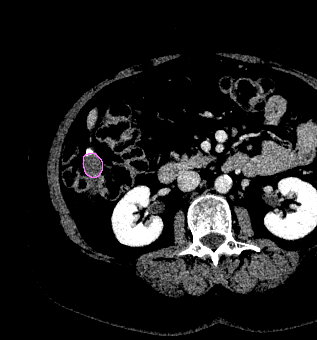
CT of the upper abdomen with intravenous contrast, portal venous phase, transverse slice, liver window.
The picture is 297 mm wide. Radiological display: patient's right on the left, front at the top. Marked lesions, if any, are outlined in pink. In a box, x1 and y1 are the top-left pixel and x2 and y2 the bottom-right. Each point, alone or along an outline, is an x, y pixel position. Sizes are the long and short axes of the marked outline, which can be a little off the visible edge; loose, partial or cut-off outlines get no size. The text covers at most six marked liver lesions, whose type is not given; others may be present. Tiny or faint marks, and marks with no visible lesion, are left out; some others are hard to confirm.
A focal lesion is seen in the right liver lobe; it measures about 2.2 x 1.7 cm on this slice.